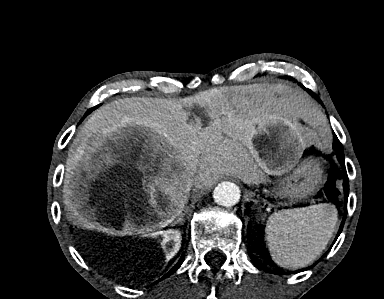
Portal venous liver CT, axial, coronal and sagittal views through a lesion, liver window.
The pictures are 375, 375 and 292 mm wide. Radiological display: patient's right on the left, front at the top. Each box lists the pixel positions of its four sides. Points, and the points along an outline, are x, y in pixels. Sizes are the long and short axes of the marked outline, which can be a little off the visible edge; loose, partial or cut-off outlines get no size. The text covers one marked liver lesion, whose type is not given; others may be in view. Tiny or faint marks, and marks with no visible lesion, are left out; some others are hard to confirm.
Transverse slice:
There is a hypoattenuating, poorly enhancing lesion in the left lobe, measuring about 49 by 48 mm. It is hypoattenuating to the liver parenchyma by about 35 HU (60 versus 95 HU). Outline: (277, 121) (280, 121) (287, 125) (297, 137) (300, 151) (299, 155) (294, 163) (287, 165) (285, 168) (280, 170) (271, 170) (266, 166) (266, 164) (259, 157) (258, 152) (253, 145) (252, 140) (253, 137) (265, 125).
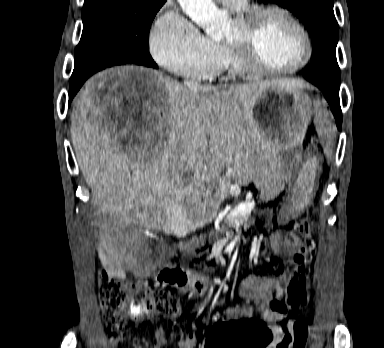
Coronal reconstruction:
86 by 43 mm overall. Its edge follows (266, 88) (282, 88) (290, 92) (300, 115) (302, 126) (291, 141) (292, 145) (299, 145) (301, 147) (300, 163) (296, 171) (286, 171) (283, 169) (278, 154) (284, 149) (285, 145) (277, 140) (267, 138) (259, 130) (253, 116) (253, 106) (257, 98).
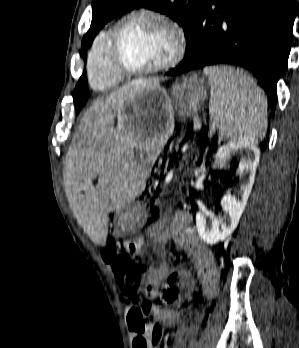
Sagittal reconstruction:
56 by 48 mm. Outline: (134, 90) (160, 90) (164, 94) (161, 101) (167, 102) (169, 122) (165, 134) (163, 134) (162, 136) (158, 136) (157, 138) (152, 138) (144, 144) (138, 142) (131, 133) (126, 130) (123, 122) (123, 106) (125, 102) (131, 97).
Conclusion: The lesion spans 50 mm transverse, 49 mm anteroposterior and 84 mm craniocaudal, volume about 70 mL.